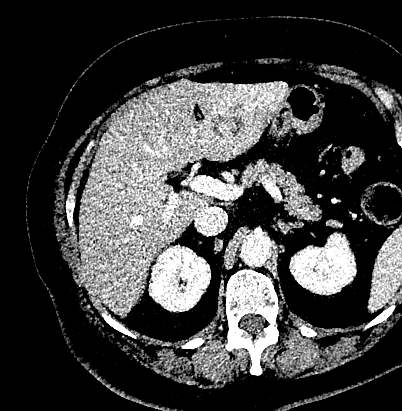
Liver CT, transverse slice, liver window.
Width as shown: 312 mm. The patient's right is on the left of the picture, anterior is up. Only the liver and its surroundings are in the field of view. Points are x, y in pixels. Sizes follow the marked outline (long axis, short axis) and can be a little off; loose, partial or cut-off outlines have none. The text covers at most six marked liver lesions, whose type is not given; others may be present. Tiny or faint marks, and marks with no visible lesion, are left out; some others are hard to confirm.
Description: A faintly hypoattenuating lesion is seen in the left lobe. It is hypoattenuating to the liver parenchyma by about 15 HU (65 versus 80 HU). Location on the image: (233, 126).
Impression: Faintly hypoattenuating lesion in the left lobe on this slice.